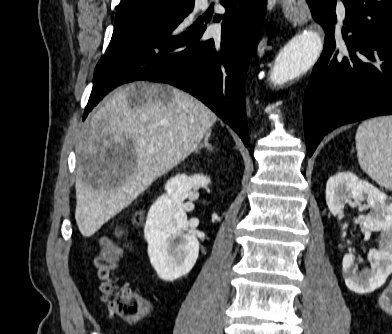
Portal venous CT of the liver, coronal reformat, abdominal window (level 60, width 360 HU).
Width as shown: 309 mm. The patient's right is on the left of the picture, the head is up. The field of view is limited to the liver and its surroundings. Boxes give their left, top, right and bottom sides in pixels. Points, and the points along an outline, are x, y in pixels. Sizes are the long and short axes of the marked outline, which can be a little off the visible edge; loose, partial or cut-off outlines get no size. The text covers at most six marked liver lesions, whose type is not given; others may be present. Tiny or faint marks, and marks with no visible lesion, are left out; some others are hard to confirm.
{"findings": "Two focal liver lesions are marked on this plane. (1) Poorly enhancing, hypoattenuating lesion, 5.9 x 5.1 cm, in the right hepatic lobe, within left=78, top=117, right=137, bottom=191. (2) Poorly enhancing, hypoattenuating mass lesion, 3.8 x 2.1 cm, in the right liver lobe, within left=127, top=81, right=173, bottom=107.", "appearance": "Lesion 1 is hypoattenuating to the liver parenchyma by about 60 HU (50 versus 110 HU).", "impression": "Multiple liver lesions in the right lobe, up to 5.9 cm here."}